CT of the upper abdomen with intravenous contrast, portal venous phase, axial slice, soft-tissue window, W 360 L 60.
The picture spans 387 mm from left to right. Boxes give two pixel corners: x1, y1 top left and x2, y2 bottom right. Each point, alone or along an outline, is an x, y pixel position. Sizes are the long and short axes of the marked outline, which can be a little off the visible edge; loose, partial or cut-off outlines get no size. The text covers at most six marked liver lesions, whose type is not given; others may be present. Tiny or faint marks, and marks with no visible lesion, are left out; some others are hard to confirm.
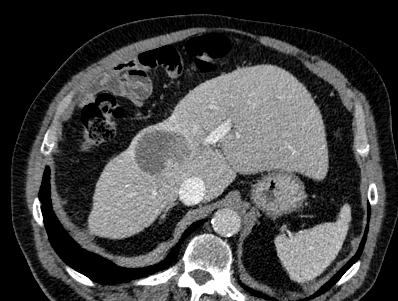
On this image: Poorly enhancing, hypoattenuating lesion in the liver, about 5.4 x 4.3 cm. Its attenuation is about 45 HU; the adjacent liver is about 110 HU. It is well circumscribed. Location on the image: x1=135 y1=130 x2=189 y2=174.
IMPRESSION: Poorly enhancing, hypoattenuating lesion in the liver, up to 5.4 cm here.